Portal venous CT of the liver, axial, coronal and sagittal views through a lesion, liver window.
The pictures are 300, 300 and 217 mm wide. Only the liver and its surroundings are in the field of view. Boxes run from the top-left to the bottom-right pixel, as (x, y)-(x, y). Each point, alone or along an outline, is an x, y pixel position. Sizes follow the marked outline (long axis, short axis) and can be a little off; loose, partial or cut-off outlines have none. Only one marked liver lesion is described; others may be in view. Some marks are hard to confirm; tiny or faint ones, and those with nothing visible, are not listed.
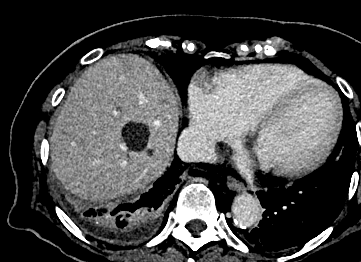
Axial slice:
Rounded hypoattenuating lesion in the liver, about 25 x 22 mm. It measures about 15 HU against about 90 HU in the liver around it. It is well circumscribed. Its outline runs through (130, 122) (141, 123) (147, 127) (148, 130) (147, 141) (145, 146) (140, 150) (130, 149) (126, 145) (123, 139) (122, 136) (123, 128).
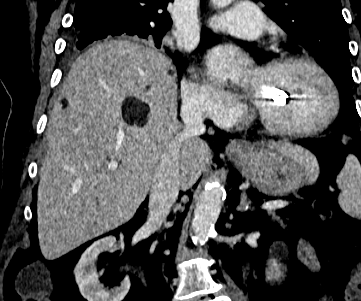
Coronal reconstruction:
27 x 23 mm. Its edge follows (128, 96) (134, 96) (135, 98) (144, 102) (147, 105) (148, 113) (146, 121) (143, 125) (129, 124) (125, 121) (122, 115) (122, 106) (124, 100).
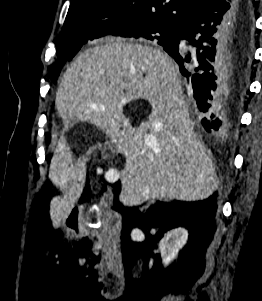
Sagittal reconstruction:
24 x 22 mm. Its outline runs through (136, 99) (146, 100) (150, 106) (150, 112) (144, 121) (142, 121) (138, 125) (132, 125) (124, 115) (123, 107) (127, 102).
IMPRESSION: The lesion is 2.2 x 2.4 x 2.5 cm in extent (transverse x anteroposterior x craniocaudal), about 6.8 mL.